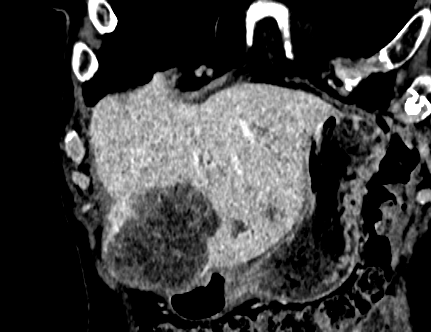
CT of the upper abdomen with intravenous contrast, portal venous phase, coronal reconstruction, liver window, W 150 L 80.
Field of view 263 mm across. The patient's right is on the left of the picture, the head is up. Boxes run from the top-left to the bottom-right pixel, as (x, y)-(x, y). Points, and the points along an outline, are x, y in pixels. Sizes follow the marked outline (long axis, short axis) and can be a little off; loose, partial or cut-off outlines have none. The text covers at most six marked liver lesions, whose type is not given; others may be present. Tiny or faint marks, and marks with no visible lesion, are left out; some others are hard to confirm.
- Findings: Three focal liver lesions are marked on this plane. (1) 7.6 x 6.7 cm poorly enhancing, hypoattenuating mass lesion in the liver, within (106, 183)-(219, 290). (2) Hypoattenuating lesion, in the left liver lobe, at (274, 214). (3) 0.9 cm hypoattenuating focal lesion in the left lobe, within (233, 221)-(245, 233).
- Appearance: Lesion 1 measures about 40 HU against about 105 HU in the liver around it.
- Impression: Three liver lesions, the largest 7.6 cm on this plane. All are hypoattenuating to the liver.